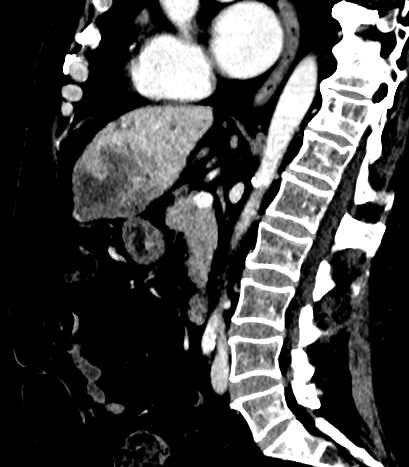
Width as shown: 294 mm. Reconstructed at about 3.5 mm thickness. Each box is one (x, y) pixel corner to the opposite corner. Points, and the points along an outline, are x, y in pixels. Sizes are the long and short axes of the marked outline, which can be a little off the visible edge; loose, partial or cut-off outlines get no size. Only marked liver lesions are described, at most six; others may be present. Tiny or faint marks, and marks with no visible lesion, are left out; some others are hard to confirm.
CT abdomen with intravenous contrast, portal venous phase, sagittal reformatted image, narrow liver window (level 80, width 150 HU).
FINDINGS: Large hypoattenuating lesion in the left hepatic lobe, subcapsular. Its attenuation is about 60 HU; the adjacent liver is about 100 HU. It enhances only in part, measuring from about 35 to 95 HU. It lies at (111, 177).
IMPRESSION: Large hypoattenuating lesion in the left hepatic lobe.